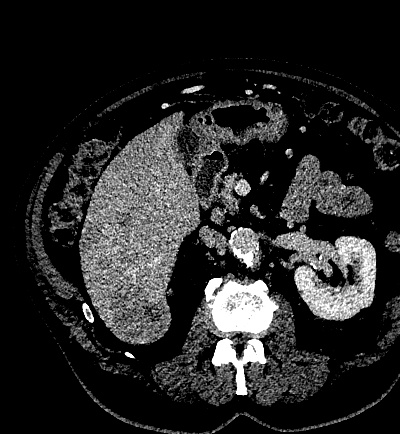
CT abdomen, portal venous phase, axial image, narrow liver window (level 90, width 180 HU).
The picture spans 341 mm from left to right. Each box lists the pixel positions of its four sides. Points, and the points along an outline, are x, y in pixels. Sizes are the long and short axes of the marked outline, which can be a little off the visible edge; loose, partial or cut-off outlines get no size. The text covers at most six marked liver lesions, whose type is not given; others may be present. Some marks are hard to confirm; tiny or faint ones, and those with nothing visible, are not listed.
Description: One marked liver lesion appears as at least three separate parts on this slice. (1a) Hypoattenuating part in the right liver lobe, posteriorly, at (132, 311). This slice passes near its lower end. (1b) Hypoattenuating part, in the right lobe, at (92, 233). It is larger on the slices above. (1c) Oval hypoattenuating part in the right lobe, at (125, 220). This slice passes near its lower end. Part 1a measures about 70 HU against about 90 HU in the liver around it.